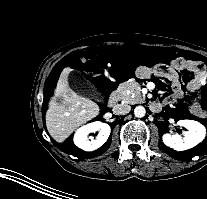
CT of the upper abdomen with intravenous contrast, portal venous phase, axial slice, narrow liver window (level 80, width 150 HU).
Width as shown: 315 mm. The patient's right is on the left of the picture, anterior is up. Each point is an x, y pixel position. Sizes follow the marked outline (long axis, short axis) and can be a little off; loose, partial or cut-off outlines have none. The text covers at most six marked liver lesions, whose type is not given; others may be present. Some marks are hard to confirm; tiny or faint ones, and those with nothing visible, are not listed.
On this image: This slice shows a rounded hypoattenuating lesion in the right liver lobe. It is larger on the slices below. It is hypoattenuating to the liver parenchyma by about 35 HU (70 versus 105 HU). Location on the image: (59, 100).
IMPRESSION: Rounded hypoattenuating lesion in the right liver lobe on this slice.